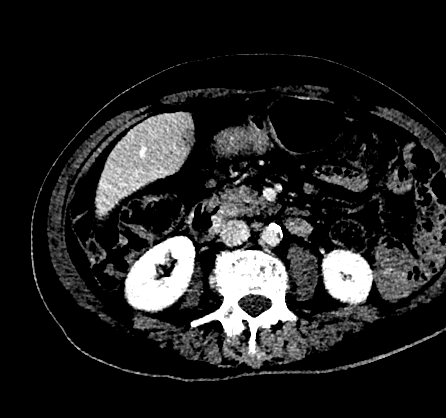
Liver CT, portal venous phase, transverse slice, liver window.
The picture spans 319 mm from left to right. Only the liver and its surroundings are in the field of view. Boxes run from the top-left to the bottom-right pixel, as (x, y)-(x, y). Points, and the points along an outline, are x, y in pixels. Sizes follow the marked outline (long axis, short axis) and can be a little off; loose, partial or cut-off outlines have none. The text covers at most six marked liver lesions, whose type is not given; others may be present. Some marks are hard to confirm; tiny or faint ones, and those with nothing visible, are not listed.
Findings: This slice shows a hypoattenuating focal lesion in the liver, subcapsular. Its attenuation is about 70 HU; the adjacent liver is about 100 HU. It lies at (188, 137).
IMPRESSION: Hypoattenuating focal lesion in the liver.